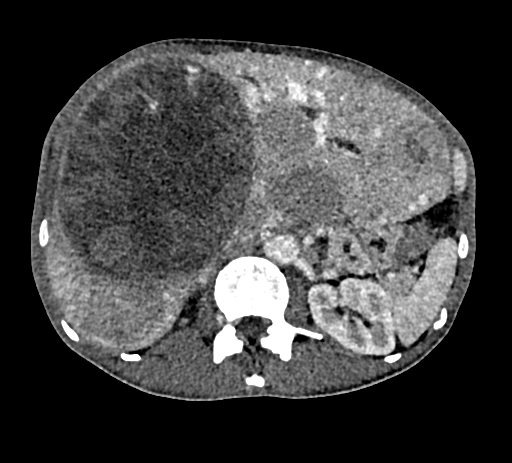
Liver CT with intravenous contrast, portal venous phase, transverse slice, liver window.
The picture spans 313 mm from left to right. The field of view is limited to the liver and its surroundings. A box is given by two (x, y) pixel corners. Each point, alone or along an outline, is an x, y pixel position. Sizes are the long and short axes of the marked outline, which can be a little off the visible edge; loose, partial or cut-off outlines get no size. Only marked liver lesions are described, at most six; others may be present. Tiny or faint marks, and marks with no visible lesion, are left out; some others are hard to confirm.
- Findings: There are three marked areas on this slice; they are parts of two liver lesions. (1a) Large hypoattenuating part in the liver, at (155, 182). (1b) Large hypoattenuating part mainly in the left lobe, at (302, 191). (2) Faintly hypoattenuating lesion in the left liver lobe, at (412, 149).
- Appearance: Part 1a measures about 45 HU against about 90 HU in the liver around it. It enhances only in part, measuring from about 20 to 75 HU.
- Impression: Multiple liver lesions in both lobes. All are hypoattenuating to the liver.